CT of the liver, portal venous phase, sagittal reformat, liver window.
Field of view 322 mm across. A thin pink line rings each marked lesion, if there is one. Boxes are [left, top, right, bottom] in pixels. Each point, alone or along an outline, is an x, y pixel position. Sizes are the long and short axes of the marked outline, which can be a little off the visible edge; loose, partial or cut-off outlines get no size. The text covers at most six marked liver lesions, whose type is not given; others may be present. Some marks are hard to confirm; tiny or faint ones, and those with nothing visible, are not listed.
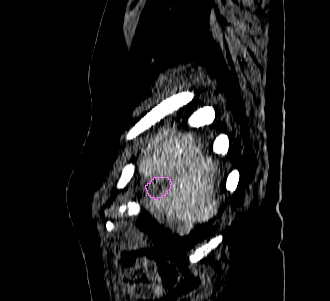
A hypoattenuating, poorly enhancing lesion is seen in the right lobe; it measures about 24 by 19 mm on this plane. It is hypoattenuating to the liver parenchyma by about 35 HU (40 versus 75 HU).